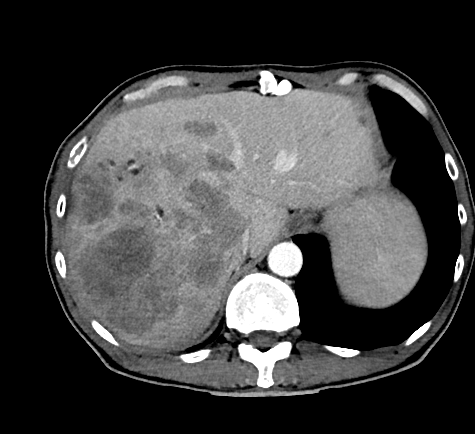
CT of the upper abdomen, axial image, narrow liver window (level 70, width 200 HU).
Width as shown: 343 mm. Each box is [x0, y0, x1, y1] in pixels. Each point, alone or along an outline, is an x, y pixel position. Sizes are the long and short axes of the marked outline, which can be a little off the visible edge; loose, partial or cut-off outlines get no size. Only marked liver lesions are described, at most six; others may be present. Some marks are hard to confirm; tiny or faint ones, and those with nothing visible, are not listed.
- Findings: This slice shows four marked areas, which belong to three liver lesions. (1a) Large hypoattenuating part mainly in the right lobe, at (132, 275). (1b) 22 x 14 mm oval hypoattenuating part mainly in the left lobe, within [206, 152, 233, 174]. (2) Hypoattenuating lesion, 24 x 12 mm, mainly in the left lobe, within [184, 121, 216, 138]. (3) Hypoattenuating focal lesion, 5 mm, in the left hepatic lobe, within [360, 118, 365, 123]. Lesion 3 is too small to characterize.
- Appearance: Part 1a measures about 60 HU against about 80 HU in the liver around it. Its outline is notched, as when neighboring lesions touch.
- Impression: Multiple liver lesions in both lobes. All are hypoattenuating to the liver.